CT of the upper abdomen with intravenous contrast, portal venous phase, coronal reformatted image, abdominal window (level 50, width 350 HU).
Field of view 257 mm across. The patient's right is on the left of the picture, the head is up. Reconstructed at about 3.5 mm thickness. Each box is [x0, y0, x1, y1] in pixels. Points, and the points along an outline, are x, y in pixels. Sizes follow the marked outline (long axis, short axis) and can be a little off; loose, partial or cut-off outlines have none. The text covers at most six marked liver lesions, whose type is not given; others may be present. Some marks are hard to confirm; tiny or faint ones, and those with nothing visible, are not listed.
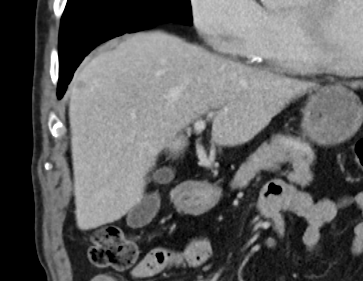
Hypoattenuating lesion in the right hepatic lobe, about 8 by 6 mm. At this size it is too small to characterize. Position: [76, 81, 86, 88].